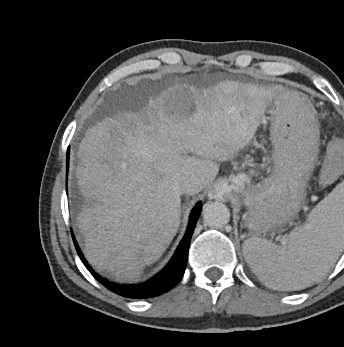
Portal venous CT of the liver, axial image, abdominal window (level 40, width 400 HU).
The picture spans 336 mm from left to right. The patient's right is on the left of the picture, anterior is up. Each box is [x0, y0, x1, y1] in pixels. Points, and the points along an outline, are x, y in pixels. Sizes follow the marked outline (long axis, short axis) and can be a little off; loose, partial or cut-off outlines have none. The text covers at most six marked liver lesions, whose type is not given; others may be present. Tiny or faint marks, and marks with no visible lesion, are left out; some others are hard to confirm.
- Findings: Round poorly enhancing, hypoattenuating mass in the left liver lobe, about 35 by 33 mm.
- Appearance: It is hypoattenuating to the liver parenchyma by about 30 HU (45 versus 75 HU).
- Position: Its bounding box is [162, 87, 195, 120].
- Impression: Round poorly enhancing, hypoattenuating mass in the left liver lobe, up to 3.5 cm here.